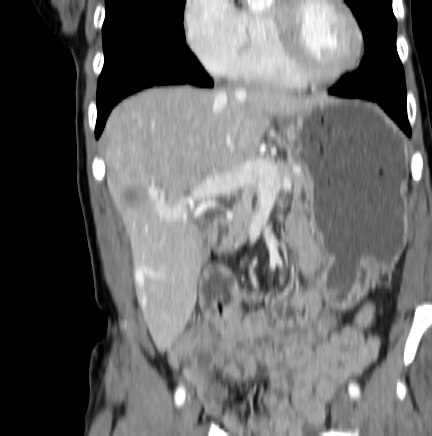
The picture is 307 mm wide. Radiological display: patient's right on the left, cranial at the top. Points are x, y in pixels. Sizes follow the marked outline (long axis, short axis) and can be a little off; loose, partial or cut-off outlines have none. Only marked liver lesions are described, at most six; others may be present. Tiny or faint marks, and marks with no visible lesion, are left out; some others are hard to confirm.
Portal venous CT of the liver, coronal reconstruction, soft-tissue window.
FINDINGS: This plane shows a hypoattenuating lesion in the right lobe. It is hypoattenuating to the liver parenchyma by about 35 HU (90 versus 125 HU). It lies at (134, 196).
Summary: Hypoattenuating lesion in the right lobe.